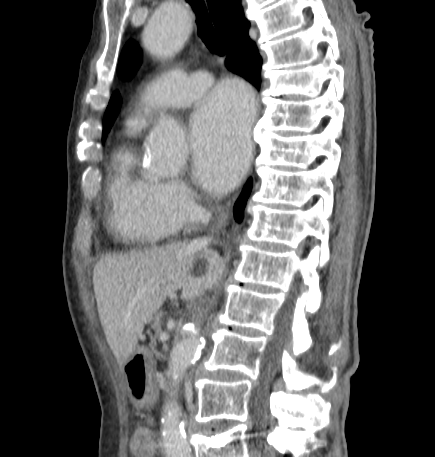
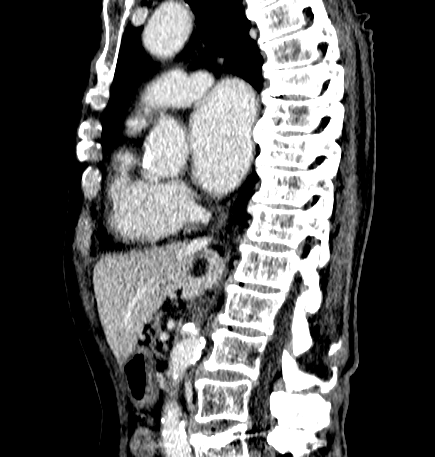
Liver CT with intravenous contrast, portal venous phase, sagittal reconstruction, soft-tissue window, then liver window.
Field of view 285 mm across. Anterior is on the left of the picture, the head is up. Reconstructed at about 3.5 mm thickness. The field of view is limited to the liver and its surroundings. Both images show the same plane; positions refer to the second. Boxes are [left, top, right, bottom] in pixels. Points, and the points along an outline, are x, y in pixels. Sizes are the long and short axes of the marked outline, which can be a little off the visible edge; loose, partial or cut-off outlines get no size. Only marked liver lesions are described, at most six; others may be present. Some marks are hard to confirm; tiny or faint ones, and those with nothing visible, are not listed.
FINDINGS: This plane shows an oval hypoattenuating focal lesion in the liver, about 1.4 x 1.0 cm. It measures about 10 HU against about 105 HU in the liver around it. It is well circumscribed. Its edge follows 196,258 203,258 206,261 206,270 202,276 193,276 191,273 192,264.
Summary: Oval hypoattenuating focal lesion in the liver, up to 1.4 cm here.